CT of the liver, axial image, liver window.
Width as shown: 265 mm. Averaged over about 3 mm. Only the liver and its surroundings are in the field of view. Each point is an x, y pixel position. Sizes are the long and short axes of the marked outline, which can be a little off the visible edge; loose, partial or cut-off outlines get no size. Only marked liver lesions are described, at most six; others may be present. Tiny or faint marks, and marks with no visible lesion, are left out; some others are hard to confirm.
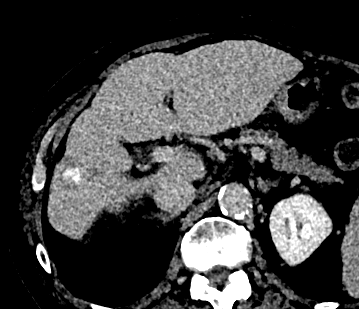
Hyperattenuating lesion in the right liver lobe. This slice passes near its upper end. It is hyperattenuating to the liver parenchyma by about 45 HU (140 versus 95 HU). Position: (74, 175).